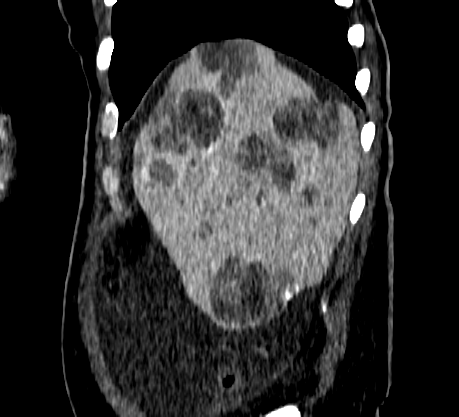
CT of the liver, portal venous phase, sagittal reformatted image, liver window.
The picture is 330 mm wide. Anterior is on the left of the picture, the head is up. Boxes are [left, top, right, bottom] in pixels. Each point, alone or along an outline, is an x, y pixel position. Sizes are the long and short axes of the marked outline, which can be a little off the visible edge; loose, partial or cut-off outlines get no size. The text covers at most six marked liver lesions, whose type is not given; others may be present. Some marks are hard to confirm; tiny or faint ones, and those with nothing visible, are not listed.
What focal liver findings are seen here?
This plane shows seven marked areas, which belong to six liver lesions. (1) Large hypoattenuating lesion, in the right liver lobe, at (317, 118). (2) Large hypoattenuating lesion in the right hepatic lobe, at (241, 292). (3a) Hypoattenuating part in the right lobe, 7.6 x 4.8 cm overall, within [151, 89, 223, 185]. (3b) Hypoattenuating, poorly enhancing part, 4.6 x 4.1 cm overall, in the right liver lobe, subcapsular, within [198, 39, 258, 96]. (4) Hypoattenuating lesion, in the right liver lobe, toward the back, at (308, 197). (5) 1.2 x 0.9 cm hypoattenuating lesion in the right hepatic lobe, within [200, 223, 211, 238].
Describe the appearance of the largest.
Lesion 1 measures about 55 HU against about 105 HU in the liver around it. It is partially enhancing, ranging from about 20 to 85 HU. It may consist of adjoining lesions.